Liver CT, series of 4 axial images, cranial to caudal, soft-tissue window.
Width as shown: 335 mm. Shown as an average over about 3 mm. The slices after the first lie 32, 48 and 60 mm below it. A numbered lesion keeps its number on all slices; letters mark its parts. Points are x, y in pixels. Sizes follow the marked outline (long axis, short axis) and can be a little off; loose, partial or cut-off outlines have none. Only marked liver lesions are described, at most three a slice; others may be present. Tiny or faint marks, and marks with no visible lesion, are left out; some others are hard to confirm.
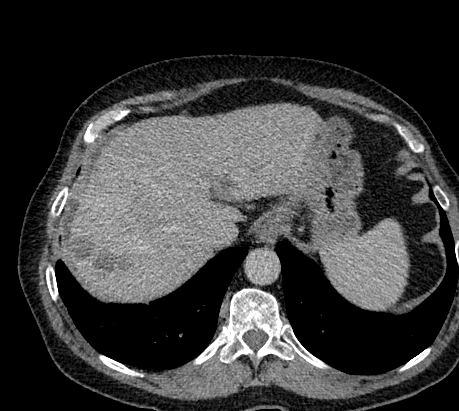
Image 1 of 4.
(1) There is a lobulated hypoattenuating mass in the right hepatic lobe, measuring about 48 by 17 mm overall. Its attenuation is about 45 HU; the adjacent liver is about 80 HU. It could be a cluster of lesions or two adjacent lesions that have merged.
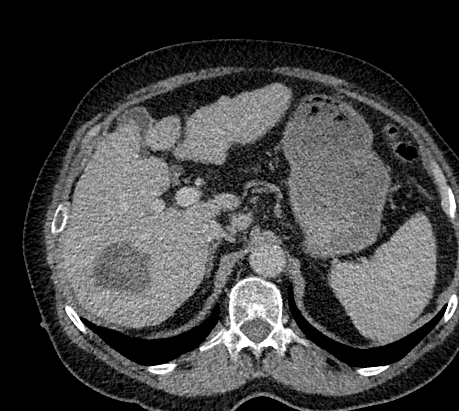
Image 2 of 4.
(2) There is a rounded hypoattenuating lesion in the right lobe, posteriorly, measuring about 45 by 42 mm. Its attenuation is about 30 HU; the adjacent liver is about 80 HU.
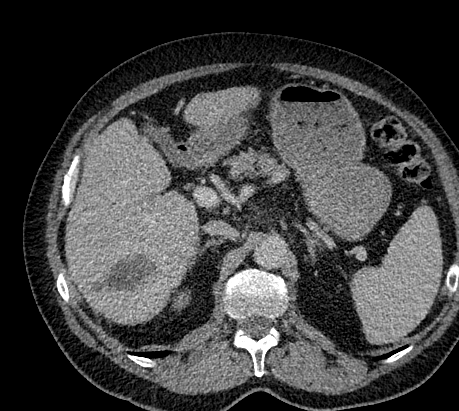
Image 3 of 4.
(2) Oval hypoattenuating mass lesion in the right lobe, toward the back, about 41 by 25 mm. It is hypoattenuating to the liver parenchyma by about 60 HU (25 versus 85 HU).
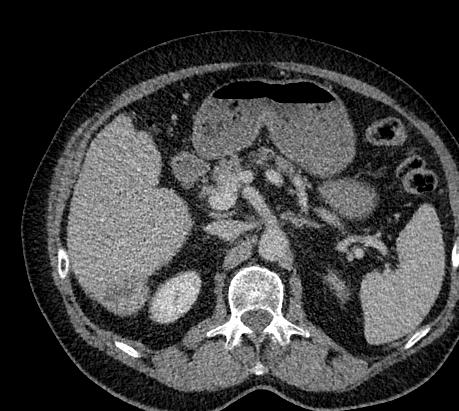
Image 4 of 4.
(2) A hypoattenuating lesion is seen in the right liver lobe, toward the back. It is larger on the slices above. It is hypoattenuating to the liver parenchyma by about 35 HU (35 versus 70 HU). Location on the image: (113, 295).
Conclusion: These slices show two marked liver lesions in the right lobe.